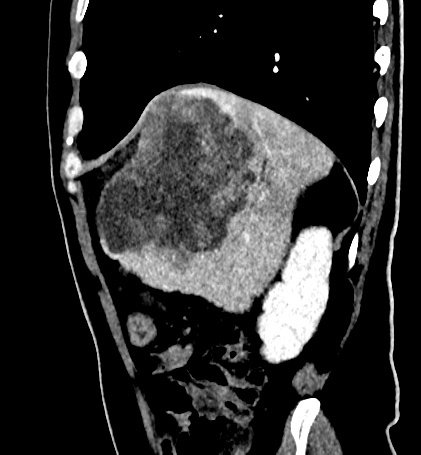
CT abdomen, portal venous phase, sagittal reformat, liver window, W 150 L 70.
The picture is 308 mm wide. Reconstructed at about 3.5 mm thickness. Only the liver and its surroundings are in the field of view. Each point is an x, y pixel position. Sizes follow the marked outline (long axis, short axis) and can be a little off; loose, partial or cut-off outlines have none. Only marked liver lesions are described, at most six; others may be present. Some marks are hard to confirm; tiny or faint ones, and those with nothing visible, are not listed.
A large hypoattenuating, poorly enhancing lesion is seen mainly in the right lobe, subcapsular. It measures about 40 HU against about 90 HU in the liver around it. It may consist of adjoining lesions. Location on the image: (194, 175).